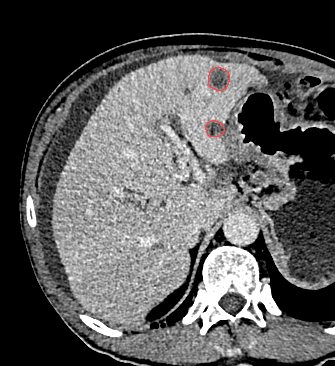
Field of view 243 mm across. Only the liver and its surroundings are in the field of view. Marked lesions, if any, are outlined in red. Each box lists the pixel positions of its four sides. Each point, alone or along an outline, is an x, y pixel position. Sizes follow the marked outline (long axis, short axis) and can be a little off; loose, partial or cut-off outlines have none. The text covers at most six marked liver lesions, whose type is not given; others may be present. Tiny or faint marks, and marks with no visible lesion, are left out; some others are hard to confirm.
CT of the upper abdomen, axial slice, narrow liver window (level 50, width 150 HU).
Two marked liver lesions are seen on this slice. (1) 16 x 15 mm round hypoattenuating lesion in the left lobe, at (218, 79). (2) 13 x 11 mm round hypoattenuating lesion in the left lobe, at (213, 128). Lesion 1 measures about 30 HU against about 80 HU in the liver around it.